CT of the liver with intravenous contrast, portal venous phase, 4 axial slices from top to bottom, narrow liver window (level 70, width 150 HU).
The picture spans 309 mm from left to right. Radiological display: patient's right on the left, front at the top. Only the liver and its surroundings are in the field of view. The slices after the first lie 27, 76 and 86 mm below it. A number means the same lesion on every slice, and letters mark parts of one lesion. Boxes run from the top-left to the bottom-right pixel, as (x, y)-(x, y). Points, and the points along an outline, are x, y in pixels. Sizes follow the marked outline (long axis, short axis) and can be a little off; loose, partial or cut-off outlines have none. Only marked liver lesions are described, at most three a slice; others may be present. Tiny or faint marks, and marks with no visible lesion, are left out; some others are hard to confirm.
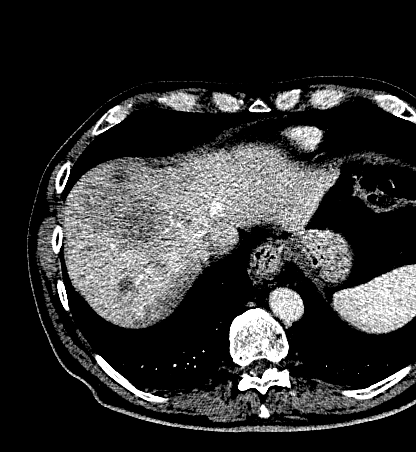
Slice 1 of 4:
There are three marked areas on this slice; they are parts of two liver lesions. (1a) Large hypoattenuating part mainly in the right lobe, at (139, 221). (2) 12 x 10 mm poorly enhancing, hypoattenuating focal lesion in the right hepatic lobe, within (118, 278)-(132, 292). (1b) Hypoattenuating part in the right lobe, at (88, 205). Part 1a's attenuation is about 65 HU; the adjacent liver is about 85 HU. Its outline is notched, as when neighboring lesions touch.
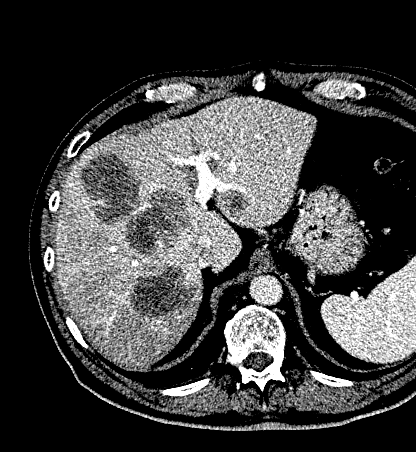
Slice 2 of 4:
This slice shows three marked areas, which belong to two liver lesions. (1a) Lobulated poorly enhancing, hypoattenuating part, 89 x 52 mm overall, mostly in the right hepatic lobe, outline (100, 153) (117, 156) (129, 168) (138, 183) (140, 208) (146, 206) (152, 193) (157, 190) (182, 196) (189, 223) (178, 231) (173, 241) (160, 244) (150, 254) (141, 254) (126, 241) (123, 220) (108, 224) (99, 220) (81, 178) (81, 171). (1b) 48 x 33 mm oval hypoattenuating, poorly enhancing part in the right liver lobe, posteriorly, within (131, 267)-(194, 316). (3) 20 x 18 mm rounded poorly enhancing, hypoattenuating lesion in the left hepatic lobe, within (221, 190)-(246, 214). Part 1a measures about 50 HU against about 95 HU in the liver around it. Its outline is notched, as when neighboring lesions touch.
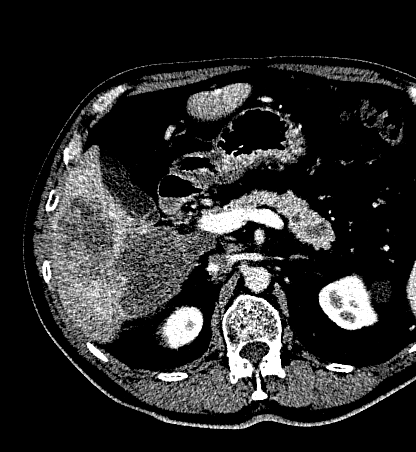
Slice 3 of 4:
One marked liver lesion appears as two separate parts on this slice. (1a) Large hypoattenuating, poorly enhancing part, mostly in the right hepatic lobe, subcapsular, at (154, 263). (1b) Hypoattenuating part, 51 x 40 mm, in the right liver lobe, within (58, 198)-(114, 265). Part 1a is hypoattenuating to the liver parenchyma by about 35 HU (45 versus 80 HU).
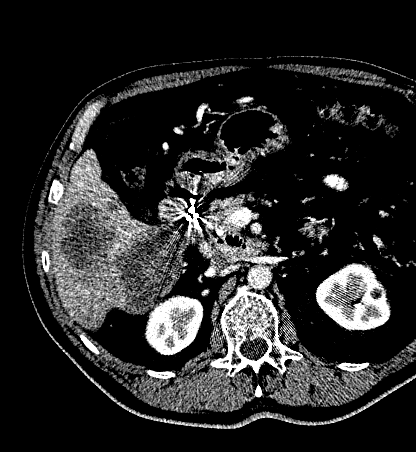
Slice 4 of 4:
One marked liver lesion appears as two separate parts on this slice. (1a) Oval hypoattenuating, poorly enhancing part, 68 x 47 mm, in the right lobe, subcapsular, within (114, 228)-(182, 312). (1b) Poorly enhancing, hypoattenuating part, in the right lobe, at (89, 233). Part 1a is hypoattenuating to the liver parenchyma by about 40 HU (40 versus 80 HU).
Impression: Three marked liver lesions are seen on these slices in both lobes.